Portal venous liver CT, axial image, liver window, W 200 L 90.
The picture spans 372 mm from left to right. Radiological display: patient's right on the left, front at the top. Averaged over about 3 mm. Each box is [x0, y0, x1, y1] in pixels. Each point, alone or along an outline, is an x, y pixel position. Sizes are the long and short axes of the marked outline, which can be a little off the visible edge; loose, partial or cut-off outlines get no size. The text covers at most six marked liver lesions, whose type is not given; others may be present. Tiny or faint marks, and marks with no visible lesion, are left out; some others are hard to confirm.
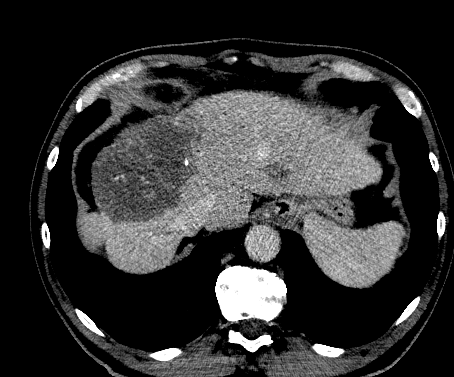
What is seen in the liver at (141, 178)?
Hypoattenuating, poorly enhancing lesion mainly in the right lobe, abutting the liver capsule, about 10.9 x 7.1 cm. It measures about 55 HU against about 105 HU in the liver around it.
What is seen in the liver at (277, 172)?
Hypoattenuating lesion in the left lobe, about 2.0 x 1.6 cm. It measures about 65 HU against about 100 HU in the liver around it.